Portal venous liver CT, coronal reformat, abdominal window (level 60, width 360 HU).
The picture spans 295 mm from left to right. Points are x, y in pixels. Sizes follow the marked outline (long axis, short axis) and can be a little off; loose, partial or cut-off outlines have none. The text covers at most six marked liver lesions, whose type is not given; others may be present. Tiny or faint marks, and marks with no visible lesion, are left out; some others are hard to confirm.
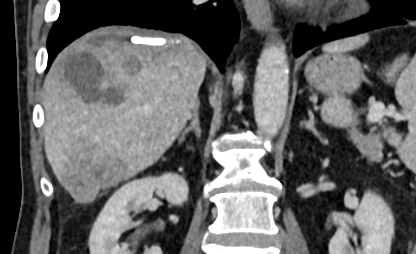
- Findings: Two focal liver lesions are marked on this plane. (1) Large hypoattenuating mass lesion in the right hepatic lobe, subcapsular, at (83, 70). (2) 50 x 40 mm hypoattenuating lesion in the right hepatic lobe, abutting the liver capsule, at (87, 171).
- Appearance: Lesion 1 measures about 40 HU against about 100 HU in the liver around it. It is partially enhancing, ranging from about 20 to 85 HU. Its outline is notched, as when neighboring lesions touch.
- Impression: Multiple liver lesions in the right lobe.